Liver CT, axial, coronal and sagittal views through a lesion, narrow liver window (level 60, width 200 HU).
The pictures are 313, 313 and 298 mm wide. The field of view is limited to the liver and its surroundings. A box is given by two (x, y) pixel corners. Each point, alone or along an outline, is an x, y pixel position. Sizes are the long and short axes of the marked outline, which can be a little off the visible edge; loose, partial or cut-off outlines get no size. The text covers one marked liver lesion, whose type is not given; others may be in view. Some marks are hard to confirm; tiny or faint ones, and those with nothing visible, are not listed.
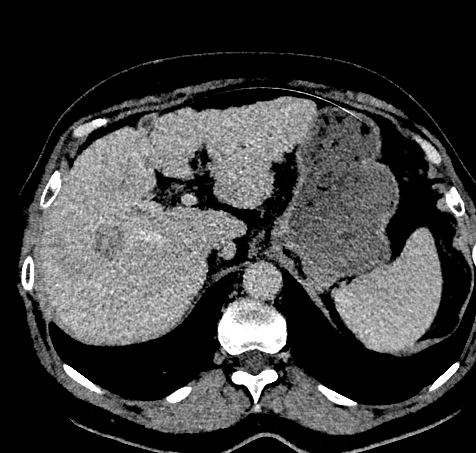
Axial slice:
A rounded hypoattenuating focal lesion is seen in the right hepatic lobe; it measures about 2.3 x 2.0 cm on this slice. It measures about 60 HU against about 85 HU in the liver around it. Outline: (104, 226) (116, 226) (123, 233) (122, 247) (112, 258) (102, 257) (94, 249) (97, 231).
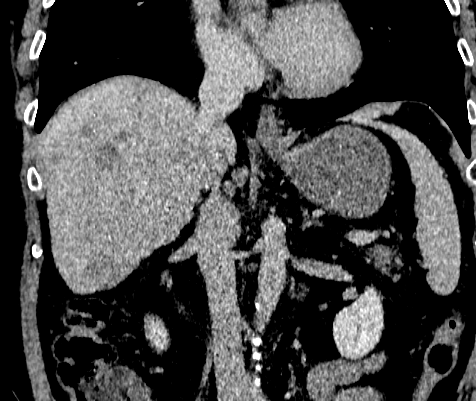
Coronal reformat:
2.1 x 1.9 cm. Its edge follows (102, 143) (116, 144) (122, 155) (122, 165) (120, 168) (112, 169) (111, 171) (98, 168) (94, 160) (94, 155) (97, 147).
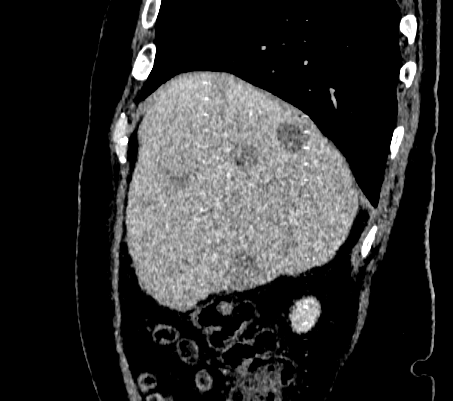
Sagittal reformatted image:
2.0 x 1.8 cm. Outline: (237, 143) (250, 144) (256, 149) (257, 155) (256, 163) (254, 165) (246, 169) (239, 169) (228, 160) (228, 153) (234, 144).
Summary: The lesion has a longest axial diameter of 23 mm over all slices, spans 27 mm from top to bottom and holds about 4.9 mL.